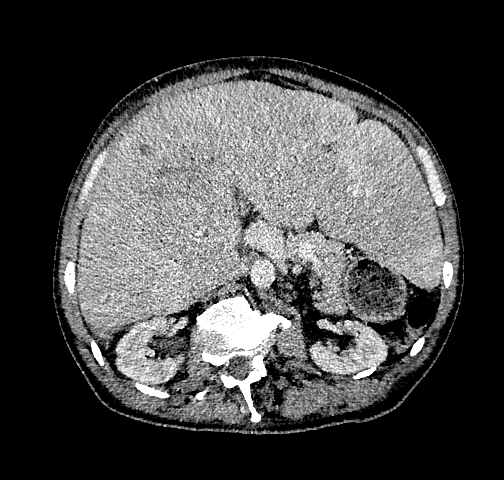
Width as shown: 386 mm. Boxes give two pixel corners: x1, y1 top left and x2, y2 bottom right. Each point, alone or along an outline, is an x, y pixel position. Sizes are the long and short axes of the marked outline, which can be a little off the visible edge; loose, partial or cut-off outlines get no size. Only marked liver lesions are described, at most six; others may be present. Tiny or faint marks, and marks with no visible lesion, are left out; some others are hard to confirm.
CT abdomen, axial slice, liver window.
Findings: At least two marked liver lesions are seen on this slice. (1) Mildly hypoattenuating mass in the liver, at (188, 172). (2) 14 by 9 mm ovoid hypoattenuating lesion in the liver, within x1=139 y1=144 x2=155 y2=155. Lesion 1 is hypoattenuating to the liver parenchyma by about 10 HU (60 versus 70 HU).
Summary: Multiple liver lesions.